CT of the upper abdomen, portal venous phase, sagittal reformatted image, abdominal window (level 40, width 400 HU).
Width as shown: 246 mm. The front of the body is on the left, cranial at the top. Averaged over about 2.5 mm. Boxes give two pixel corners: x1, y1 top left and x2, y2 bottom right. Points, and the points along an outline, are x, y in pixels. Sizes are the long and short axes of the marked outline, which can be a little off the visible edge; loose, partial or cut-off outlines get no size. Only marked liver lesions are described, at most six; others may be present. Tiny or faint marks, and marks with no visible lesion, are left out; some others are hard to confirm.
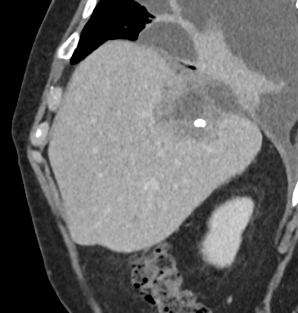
- Findings: There is a hypoattenuating mass in the right liver lobe, measuring about 7.3 x 6.1 cm.
- Appearance: It is hypoattenuating to the liver parenchyma by about 45 HU (60 versus 105 HU). It is heterogeneous, ranging from about 20 to 95 HU. It contains markedly hyperattenuating material (over 1000 HU) at (199, 122).
- Position: 170,66 196,70 197,72 222,80 230,86 237,97 240,108 236,113 225,113 223,115 217,125 216,135 213,139 201,141 179,139 156,122 153,115 153,108 159,100 160,91 167,77.
- Impression: Hypoattenuating mass in the right liver lobe, up to 7.3 cm here.